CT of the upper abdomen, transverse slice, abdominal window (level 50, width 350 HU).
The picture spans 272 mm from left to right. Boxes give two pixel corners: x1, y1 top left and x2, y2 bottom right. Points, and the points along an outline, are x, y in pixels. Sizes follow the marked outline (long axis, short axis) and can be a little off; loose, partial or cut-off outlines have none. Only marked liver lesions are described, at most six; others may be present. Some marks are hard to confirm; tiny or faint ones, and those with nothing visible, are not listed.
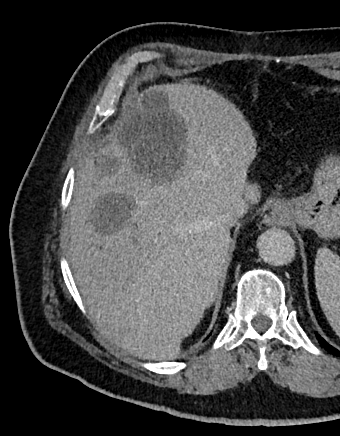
FINDINGS: This slice shows two marked areas that join into one lesion outside it. (1a) Lobulated hypoattenuating part, 86 x 63 mm overall, in the liver, outline 150,90 163,92 168,98 170,107 185,122 186,158 180,173 170,182 157,184 134,173 124,162 113,175 98,177 94,166 95,158 100,154 123,158 123,150 116,136 117,128 127,106 139,102 143,95. (1b) 41 x 33 mm hypoattenuating part in the right lobe, outline 111,192 124,194 131,197 134,201 135,207 131,214 129,223 124,228 115,233 102,235 96,232 87,221 88,214 93,206 94,201 99,196. Part 1a measures about 15 HU against about 65 HU in the liver around it. It may consist of adjoining lesions.